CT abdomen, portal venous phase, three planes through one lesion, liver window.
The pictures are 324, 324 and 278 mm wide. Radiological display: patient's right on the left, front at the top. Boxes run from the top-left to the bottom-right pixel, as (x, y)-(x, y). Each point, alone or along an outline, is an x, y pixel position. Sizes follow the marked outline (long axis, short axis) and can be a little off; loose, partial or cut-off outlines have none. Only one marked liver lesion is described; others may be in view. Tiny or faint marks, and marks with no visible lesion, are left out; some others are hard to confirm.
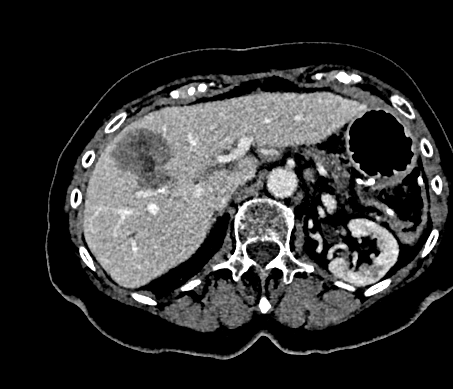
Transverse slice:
There is a hypoattenuating, poorly enhancing lesion in the right hepatic lobe, measuring about 48 by 38 mm. It is hypoattenuating to the liver parenchyma by about 45 HU (60 versus 105 HU). Outline: (136, 128) (143, 128) (160, 134) (171, 151) (171, 158) (166, 165) (170, 179) (167, 183) (156, 188) (141, 187) (130, 172) (117, 166) (111, 156) (111, 151) (121, 136) (125, 132).
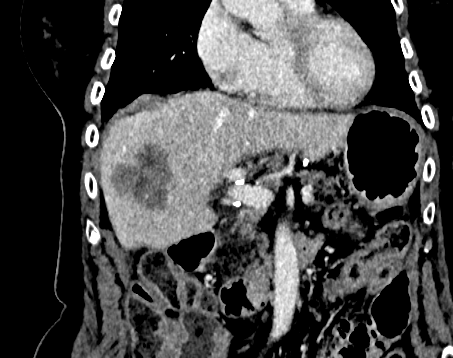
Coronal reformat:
48 by 44 mm. Its outline runs through (145, 144) (158, 145) (168, 155) (167, 161) (172, 177) (168, 186) (167, 200) (163, 209) (147, 209) (146, 207) (139, 205) (133, 199) (118, 195) (111, 184) (111, 176) (116, 166) (121, 162) (128, 161) (134, 157) (140, 148).
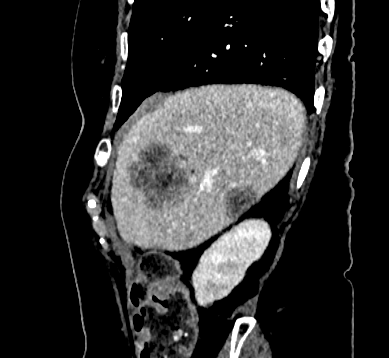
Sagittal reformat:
49 by 39 mm. Outline: (149, 144) (167, 145) (173, 156) (178, 159) (186, 169) (189, 180) (189, 189) (179, 205) (161, 207) (160, 209) (151, 209) (145, 205) (140, 194) (131, 184) (129, 166) (131, 162) (138, 156) (142, 148).
Impression: The lesion has a longest axial diameter of 49 mm over all slices, spans 48 mm from top to bottom and holds about 40 mL.